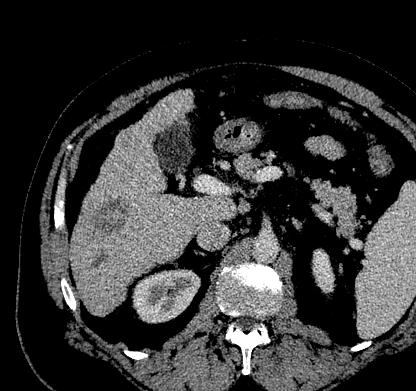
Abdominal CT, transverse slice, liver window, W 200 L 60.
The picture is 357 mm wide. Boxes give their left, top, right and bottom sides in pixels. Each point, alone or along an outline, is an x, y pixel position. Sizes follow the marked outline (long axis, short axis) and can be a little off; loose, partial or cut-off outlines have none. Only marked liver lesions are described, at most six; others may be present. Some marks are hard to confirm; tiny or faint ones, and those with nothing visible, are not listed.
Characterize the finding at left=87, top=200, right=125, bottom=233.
Hypoattenuating lesion in the right lobe, about 34 x 27 mm. It measures about 50 HU against about 70 HU in the liver around it.
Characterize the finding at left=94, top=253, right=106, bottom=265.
Ovoid hypoattenuating lesion in the right lobe, toward the back, about 13 x 7 mm. It measures about 30 HU against about 70 HU in the liver around it.